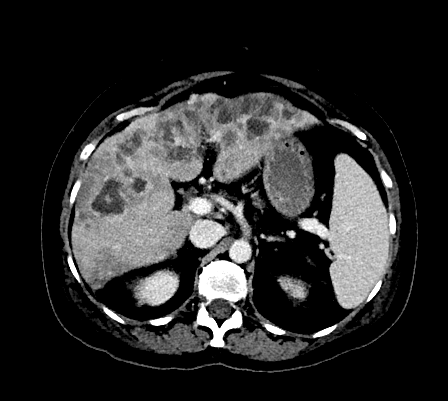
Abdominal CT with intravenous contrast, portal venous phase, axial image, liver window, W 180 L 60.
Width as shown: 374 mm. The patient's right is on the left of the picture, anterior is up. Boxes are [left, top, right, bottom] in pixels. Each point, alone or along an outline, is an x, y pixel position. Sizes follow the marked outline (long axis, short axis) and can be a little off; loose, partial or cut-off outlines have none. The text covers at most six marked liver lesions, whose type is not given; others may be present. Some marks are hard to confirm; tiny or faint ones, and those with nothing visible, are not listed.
Findings: There are at least six marked areas on this slice; they are parts of at least five liver lesions. (1) Large hypoattenuating lesion mostly in the left hepatic lobe, subcapsular, at (176, 137). (2) Hypoattenuating mass lesion mainly in the right lobe, at (113, 196). (3a) Hypoattenuating part in the right lobe, posteriorly, at (106, 257). This slice passes near its lower end. (4) Round hypoattenuating lesion, 12 x 11 mm, in the left hepatic lobe, within [222, 131, 235, 144]. (3b) Hypoattenuating part, in the right liver lobe, posteriorly, abutting the liver capsule, at (97, 280). This slice passes near its lower end. (5) Hypoattenuating lesion, 6 mm, in the right liver lobe, within [80, 214, 86, 219]. Lesion 1's attenuation is about 45 HU; the adjacent liver is about 80 HU. It is partially enhancing, ranging from about 15 to 80 HU. It may consist of adjoining lesions.
Summary: Multiple liver lesions in both lobes. All are hypoattenuating to the liver.